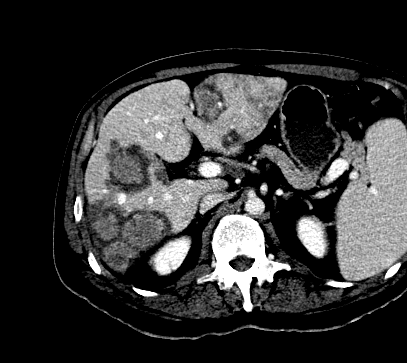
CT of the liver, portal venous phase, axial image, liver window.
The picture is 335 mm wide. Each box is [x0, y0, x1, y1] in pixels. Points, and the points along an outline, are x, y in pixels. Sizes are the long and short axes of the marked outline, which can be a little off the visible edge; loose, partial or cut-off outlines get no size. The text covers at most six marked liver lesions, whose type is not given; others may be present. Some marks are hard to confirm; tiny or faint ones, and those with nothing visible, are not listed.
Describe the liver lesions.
There are at least six marked areas on this slice; they are parts of at least four liver lesions. (1a) Large hypoattenuating part, in the right liver lobe, at (114, 234). (1b) Hypoattenuating part, 48 x 40 mm, in the right lobe, outline 113,140 117,141 122,146 127,146 132,144 138,145 150,158 151,160 151,165 149,168 150,182 145,188 138,191 127,193 117,190 109,184 108,181 110,178 110,164 107,154 110,151 111,148 110,144 111,141. (2) 30 x 20 mm hypoattenuating lesion mostly in the left hepatic lobe, outline 205,86 214,89 219,95 219,113 211,121 206,121 201,117 197,105 196,98 197,92 202,87. (3) 18 x 14 mm hypoattenuating, poorly enhancing focal lesion in the left lobe, outline 230,130 235,130 242,136 243,139 237,145 225,147 222,144 222,138. (1c) Hypoattenuating part in the left liver lobe, at (264, 110). (4) Hypoattenuating lesion, in the right lobe, at (160, 175).
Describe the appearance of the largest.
Part 1a measures about 65 HU against about 110 HU in the liver around it.